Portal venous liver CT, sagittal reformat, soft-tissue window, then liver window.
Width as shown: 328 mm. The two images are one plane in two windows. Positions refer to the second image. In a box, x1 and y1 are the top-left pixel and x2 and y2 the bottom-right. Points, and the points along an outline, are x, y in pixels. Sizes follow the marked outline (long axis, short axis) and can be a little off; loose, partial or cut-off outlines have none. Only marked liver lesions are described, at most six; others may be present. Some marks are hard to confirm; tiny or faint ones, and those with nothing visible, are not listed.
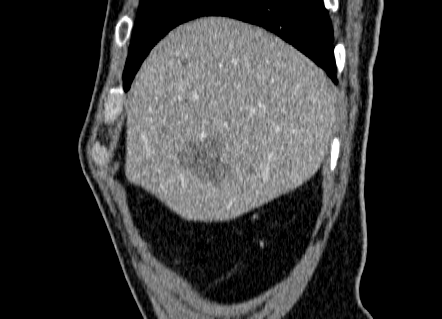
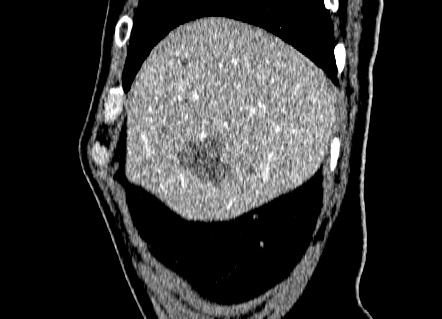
Description: Three focal liver lesions are marked on this plane. (1) 41 by 35 mm hypoattenuating, poorly enhancing lesion in the right hepatic lobe, within x1=178 y1=133 x2=229 y2=187. (2) Hypoattenuating lesion, 5 mm, in the right hepatic lobe, within x1=181 y1=59 x2=186 y2=64. (3) 4 mm hypoattenuating lesion in the right hepatic lobe, within x1=249 y1=168 x2=253 y2=173. Lesions 2 and 3 are too small to characterize. Lesion 1's attenuation is about 45 HU; the adjacent liver is about 85 HU.
Conclusion: Three liver lesions in the right lobe, the largest 4.1 cm on this plane. All are hypoattenuating to the liver.